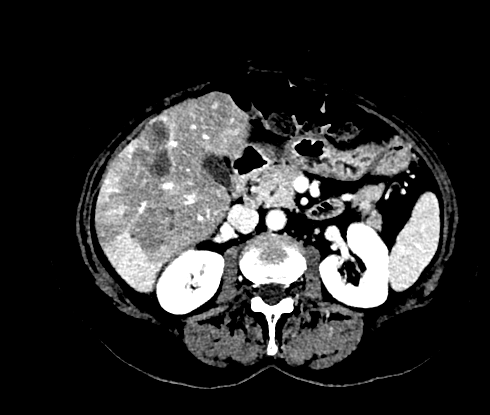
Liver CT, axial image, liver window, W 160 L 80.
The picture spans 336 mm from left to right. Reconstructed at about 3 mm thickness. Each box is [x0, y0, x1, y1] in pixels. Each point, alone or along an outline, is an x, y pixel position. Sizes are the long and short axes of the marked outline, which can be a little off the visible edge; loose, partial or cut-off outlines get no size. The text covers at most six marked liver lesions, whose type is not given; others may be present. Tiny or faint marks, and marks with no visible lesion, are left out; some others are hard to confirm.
Two marked liver lesions are seen on this slice. (1) Heterogeneous mass lesion, in the right lobe, at (156, 227). (2) Hypoattenuating mass mostly in the right hepatic lobe, at (152, 153).